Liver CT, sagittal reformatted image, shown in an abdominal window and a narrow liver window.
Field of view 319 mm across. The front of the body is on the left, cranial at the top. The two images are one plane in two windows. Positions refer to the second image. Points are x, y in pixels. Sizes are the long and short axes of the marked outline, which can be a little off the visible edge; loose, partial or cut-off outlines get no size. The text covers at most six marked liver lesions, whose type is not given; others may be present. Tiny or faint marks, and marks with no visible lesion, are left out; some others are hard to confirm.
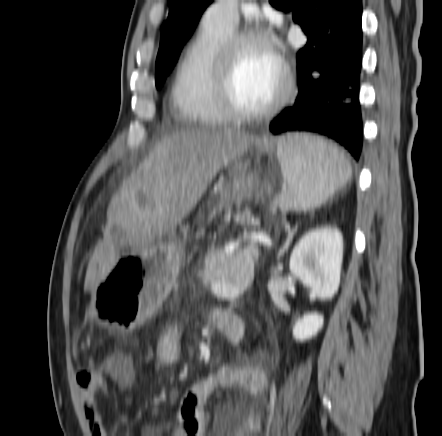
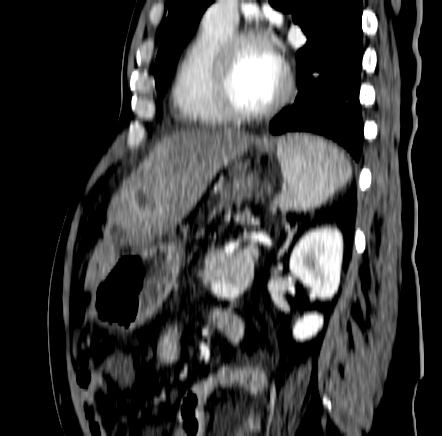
- Findings: Two focal liver lesions are marked on this plane. (1) Hypoattenuating lesion in the left liver lobe, at (143, 200). This plane passes near its edge. (2) Oval hypoattenuating focal lesion, 11 x 8 mm, in the left lobe, at (119, 233).
- Appearance: Lesion 1 measures about 40 HU against about 75 HU in the liver around it.
- Impression: Two liver lesions in the left lobe on this plane.